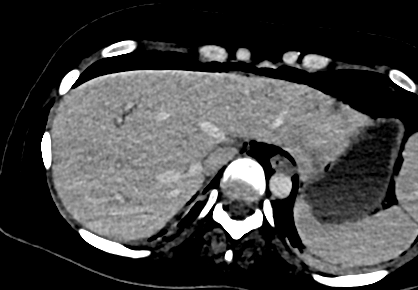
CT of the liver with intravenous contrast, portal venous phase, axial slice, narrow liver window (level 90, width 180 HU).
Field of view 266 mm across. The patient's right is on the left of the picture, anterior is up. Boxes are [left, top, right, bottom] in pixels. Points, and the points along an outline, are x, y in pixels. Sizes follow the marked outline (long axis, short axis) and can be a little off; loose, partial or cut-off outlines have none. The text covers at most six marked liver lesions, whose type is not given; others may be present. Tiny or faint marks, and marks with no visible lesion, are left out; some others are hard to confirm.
On this image: This slice shows a hypoattenuating focal lesion in the left hepatic lobe, subcapsular. Position: (335, 108).
Conclusion: Hypoattenuating focal lesion in the left hepatic lobe.